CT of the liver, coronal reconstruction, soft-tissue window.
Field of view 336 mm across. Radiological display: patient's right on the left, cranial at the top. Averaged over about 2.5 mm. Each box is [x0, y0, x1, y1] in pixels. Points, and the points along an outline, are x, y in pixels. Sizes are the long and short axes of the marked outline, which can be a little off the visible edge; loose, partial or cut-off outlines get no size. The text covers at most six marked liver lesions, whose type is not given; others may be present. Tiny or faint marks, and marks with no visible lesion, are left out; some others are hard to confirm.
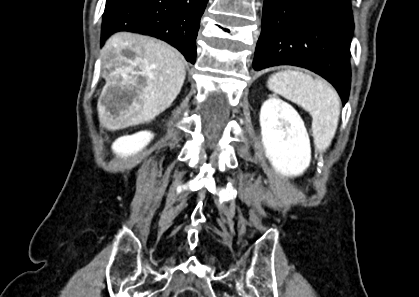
Description: This plane shows a large hypoattenuating mass lesion in the right liver lobe. It is hypoattenuating to the liver parenchyma by about 55 HU (80 versus 135 HU). It is heterogeneous, ranging from about 30 to 150 HU. It could be a cluster of lesions or two adjacent lesions that have merged. Location on the image: (121, 99).
Summary: Large hypoattenuating mass lesion in the right liver lobe.